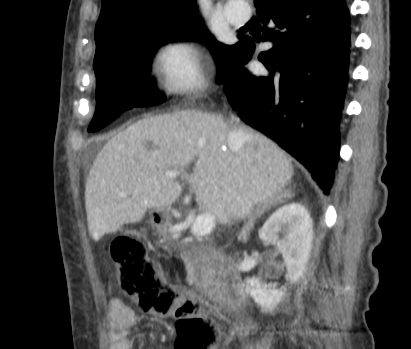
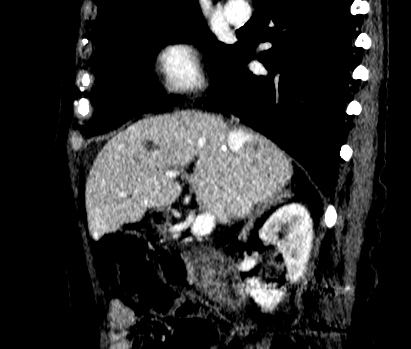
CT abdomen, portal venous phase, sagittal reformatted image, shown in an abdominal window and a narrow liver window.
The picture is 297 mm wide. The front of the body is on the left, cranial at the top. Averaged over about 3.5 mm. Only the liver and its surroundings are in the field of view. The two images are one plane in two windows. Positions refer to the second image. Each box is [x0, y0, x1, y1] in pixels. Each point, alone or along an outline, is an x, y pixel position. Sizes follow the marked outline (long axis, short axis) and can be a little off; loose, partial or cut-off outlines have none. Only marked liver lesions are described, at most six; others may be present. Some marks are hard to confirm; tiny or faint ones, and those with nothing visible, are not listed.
On this image: Hypoattenuating focal lesion in the liver, about 9 mm. It is too small to characterize. Its bounding box is [144, 140, 155, 150].
Summary: Hypoattenuating focal lesion, 9 mm, in the liver.